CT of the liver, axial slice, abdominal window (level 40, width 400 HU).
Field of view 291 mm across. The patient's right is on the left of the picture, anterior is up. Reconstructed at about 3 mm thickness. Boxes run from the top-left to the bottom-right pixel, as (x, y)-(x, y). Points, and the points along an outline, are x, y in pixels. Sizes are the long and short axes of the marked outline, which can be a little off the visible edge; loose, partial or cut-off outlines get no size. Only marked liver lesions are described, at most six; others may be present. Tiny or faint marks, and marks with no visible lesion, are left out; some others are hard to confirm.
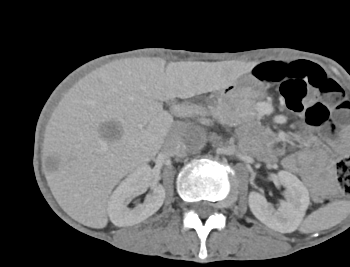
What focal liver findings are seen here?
Two focal liver lesions are marked on this slice. (1) 21 x 20 mm round hypoattenuating focal lesion in the right hepatic lobe, outline (109, 120) (118, 121) (122, 128) (121, 137) (114, 142) (108, 142) (104, 140) (100, 136) (98, 131) (99, 125). (2) Rounded hypoattenuating lesion in the right liver lobe, at (52, 163). This slice passes near its upper end.
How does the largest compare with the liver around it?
Lesion 1's attenuation is about 50 HU; the adjacent liver is about 95 HU.